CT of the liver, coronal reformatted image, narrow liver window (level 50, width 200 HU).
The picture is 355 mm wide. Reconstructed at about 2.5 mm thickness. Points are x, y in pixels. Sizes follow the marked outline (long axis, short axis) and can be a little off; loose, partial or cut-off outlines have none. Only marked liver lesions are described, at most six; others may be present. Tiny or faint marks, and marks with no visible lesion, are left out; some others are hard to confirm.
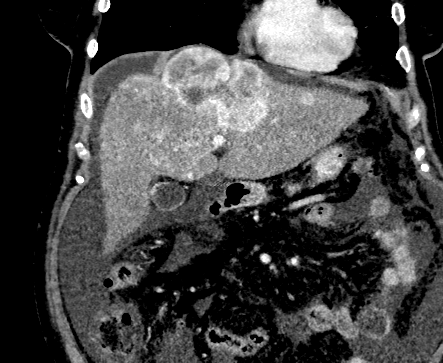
On this image: Two focal liver lesions are marked on this plane. (1) Large lobulated hyperattenuating mass, mostly in the left hepatic lobe, at (204, 81). (2) 11 x 11 mm hyperattenuating lesion in the left hepatic lobe, at (307, 98). Lesion 1 measures about 85 HU against about 65 HU in the liver around it. It is heterogeneous, ranging from about 45 to 125 HU. It could be a cluster of lesions or two adjacent lesions that have merged.
Summary: Two liver lesions in the left lobe on this plane.